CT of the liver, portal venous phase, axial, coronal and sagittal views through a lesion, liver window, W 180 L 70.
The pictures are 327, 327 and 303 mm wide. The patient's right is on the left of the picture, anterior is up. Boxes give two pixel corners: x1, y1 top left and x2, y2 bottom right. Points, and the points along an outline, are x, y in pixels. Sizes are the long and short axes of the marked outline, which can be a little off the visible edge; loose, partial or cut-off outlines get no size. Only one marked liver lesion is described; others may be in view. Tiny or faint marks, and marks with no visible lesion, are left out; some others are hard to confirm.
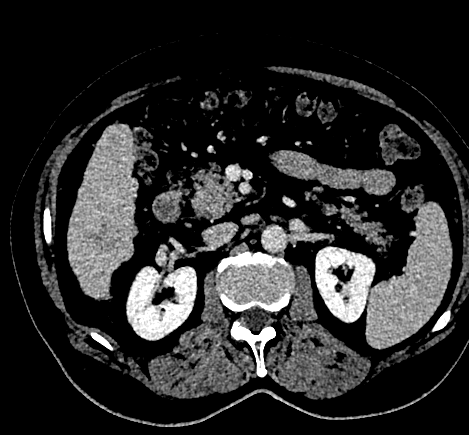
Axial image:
This slice shows a round slightly hypoattenuating lesion in the right lobe, about 2.1 x 1.8 cm. Its attenuation is about 75 HU; the adjacent liver is about 90 HU. Outline: 103,224 116,229 119,236 119,239 114,246 107,249 99,248 90,237 90,235.
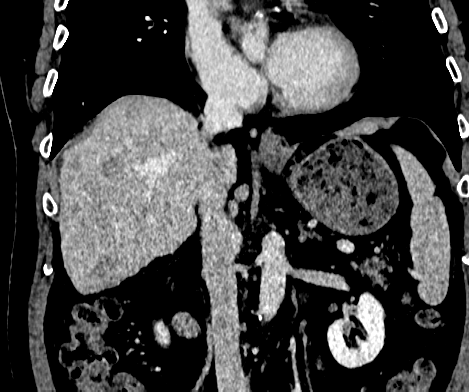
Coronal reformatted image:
2.2 x 2.0 cm. Outline: 105,255 106,257 110,257 115,260 118,265 118,277 116,282 110,284 109,286 104,286 91,274 91,270 95,262.
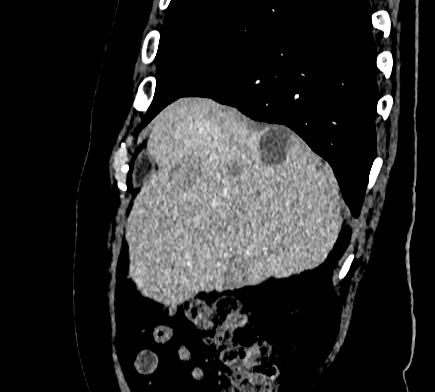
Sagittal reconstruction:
2.2 x 1.8 cm. Its outline runs through 234,255 246,261 249,273 243,282 236,284 235,286 231,286 226,282 224,272 227,269 229,258 233,257.
Impression: The lesion has a longest axial diameter of 21 mm over all slices, spans 22 mm from top to bottom and holds about 3.4 mL.